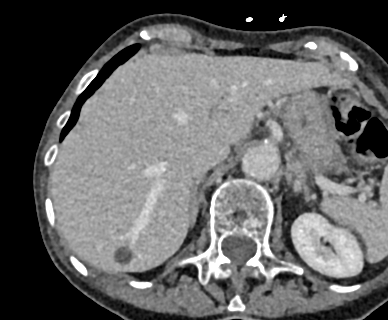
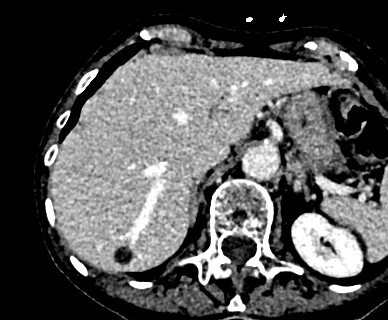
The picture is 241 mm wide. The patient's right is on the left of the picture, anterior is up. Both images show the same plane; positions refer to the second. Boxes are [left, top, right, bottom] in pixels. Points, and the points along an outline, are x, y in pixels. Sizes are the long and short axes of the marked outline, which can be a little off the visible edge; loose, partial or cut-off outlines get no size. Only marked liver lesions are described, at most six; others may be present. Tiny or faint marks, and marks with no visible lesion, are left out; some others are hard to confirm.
CT of the liver, portal venous phase, transverse slice, shown in an abdominal window and a narrow liver window.
Round hypoattenuating focal lesion in the right hepatic lobe, toward the back. This slice passes near its lower end. Its attenuation is about 10 HU; the adjacent liver is about 110 HU. It is well defined. Position: (123, 255).